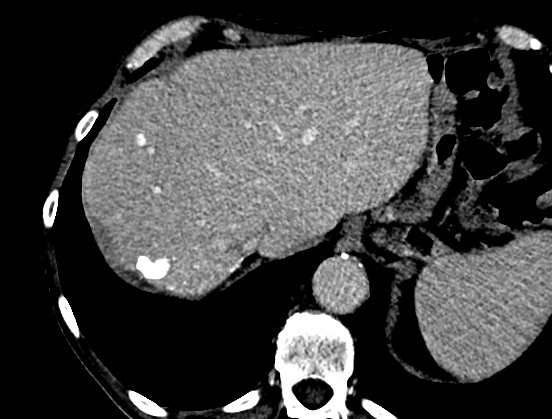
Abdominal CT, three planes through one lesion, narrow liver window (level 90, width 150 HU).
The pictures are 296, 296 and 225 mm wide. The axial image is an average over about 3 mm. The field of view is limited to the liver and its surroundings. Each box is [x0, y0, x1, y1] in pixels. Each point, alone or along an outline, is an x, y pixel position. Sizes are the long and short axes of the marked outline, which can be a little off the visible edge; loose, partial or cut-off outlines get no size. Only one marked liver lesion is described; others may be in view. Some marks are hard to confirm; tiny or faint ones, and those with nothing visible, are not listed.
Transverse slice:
Oval markedly hyperattenuating focal lesion in the right liver lobe, about 1.7 x 1.3 cm. A markedly hyperattenuating focus of over 500 HU lies within it at (155, 272). Its bounding box is [137, 255, 166, 278].
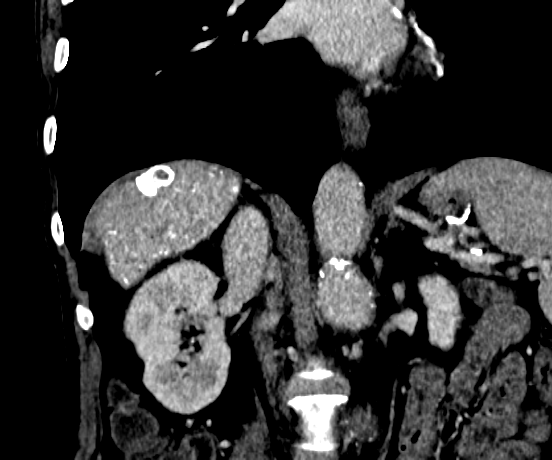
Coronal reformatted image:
1.9 x 1.6 cm. Its bounding box is [136, 166, 169, 196].
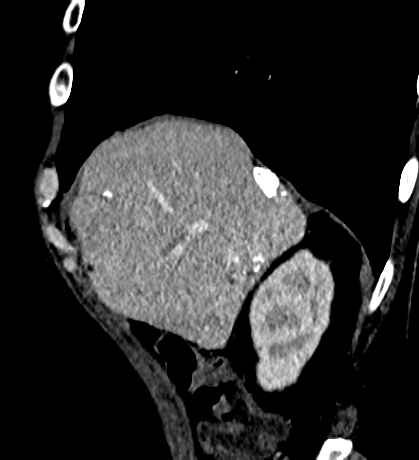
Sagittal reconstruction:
1.7 x 1.4 cm. Position: [253, 166, 279, 196].
Summary: The lesion is 1.8 x 1.4 x 1.7 cm in extent (transverse x anteroposterior x craniocaudal), about 2.3 mL.